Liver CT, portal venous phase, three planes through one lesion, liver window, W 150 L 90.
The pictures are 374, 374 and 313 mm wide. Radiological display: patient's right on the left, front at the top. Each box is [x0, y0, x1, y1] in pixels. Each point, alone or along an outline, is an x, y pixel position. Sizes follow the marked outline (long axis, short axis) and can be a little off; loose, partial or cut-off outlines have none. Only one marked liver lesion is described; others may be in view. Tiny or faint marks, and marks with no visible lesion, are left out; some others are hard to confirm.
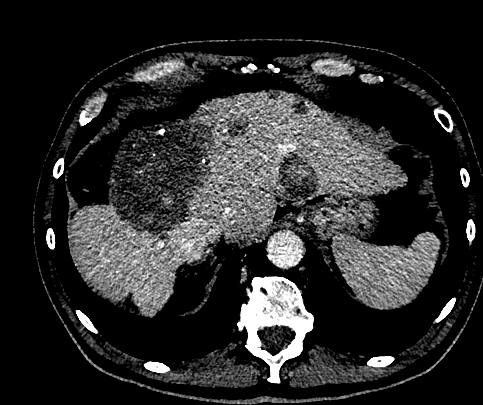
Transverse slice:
This slice shows a hypoattenuating lesion in the left liver lobe, about 36 by 28 mm. It is hypoattenuating to the liver parenchyma by about 40 HU (55 versus 95 HU). It is partially enhancing, ranging from about 20 to 90 HU. Position: [279, 153, 317, 197].
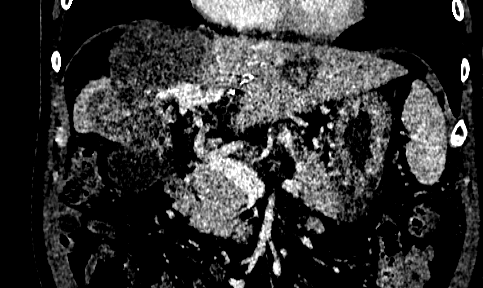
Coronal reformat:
33 by 31 mm. It lies within [278, 53, 319, 91].
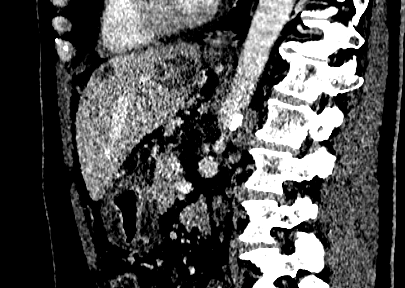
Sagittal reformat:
34 by 29 mm. Location on the image: [155, 53, 197, 90].
Summary: The lesion spans 32 mm transverse, 35 mm anteroposterior and 30 mm craniocaudal, volume about 14 mL.